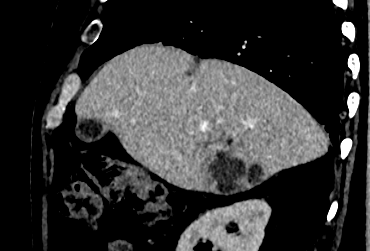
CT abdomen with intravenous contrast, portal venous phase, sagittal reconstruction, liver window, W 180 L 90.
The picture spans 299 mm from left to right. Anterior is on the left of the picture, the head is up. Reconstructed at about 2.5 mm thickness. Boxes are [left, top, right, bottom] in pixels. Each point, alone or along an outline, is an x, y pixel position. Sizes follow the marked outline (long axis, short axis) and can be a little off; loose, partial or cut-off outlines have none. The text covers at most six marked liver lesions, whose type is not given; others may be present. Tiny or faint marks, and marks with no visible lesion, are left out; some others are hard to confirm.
Description: A lobulated hypoattenuating mass lesion is seen in the right lobe, abutting the liver capsule; it measures about 47 by 44 mm overall on this plane. It is hypoattenuating to the liver parenchyma by about 60 HU (35 versus 95 HU). It enhances only in part, measuring from about 15 to 75 HU. It could be a cluster of lesions or two adjacent lesions that have merged. It lies within [207, 139, 263, 193].
Conclusion: Lobulated hypoattenuating mass lesion in the right lobe, up to 4.7 cm here.